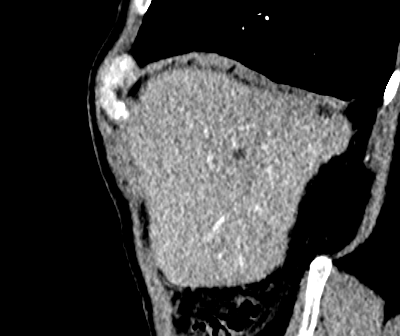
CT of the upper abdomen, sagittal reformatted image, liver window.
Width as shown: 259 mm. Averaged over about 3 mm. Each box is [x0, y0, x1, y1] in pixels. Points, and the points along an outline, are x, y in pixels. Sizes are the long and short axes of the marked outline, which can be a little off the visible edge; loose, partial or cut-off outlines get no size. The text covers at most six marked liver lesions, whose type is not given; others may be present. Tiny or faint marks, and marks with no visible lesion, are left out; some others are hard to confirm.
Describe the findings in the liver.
This plane shows two marked liver lesions. (1) 11 by 10 mm round hypoattenuating focal lesion in the right lobe, posteriorly, within [317, 103, 331, 116]. (2) Hypoattenuating focal lesion, 8 mm, in the right lobe, within [234, 148, 244, 159]. Lesion 2 is too small to characterize.
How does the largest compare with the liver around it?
Lesion 1 is hypoattenuating to the liver parenchyma by about 55 HU (-10 versus 45 HU).